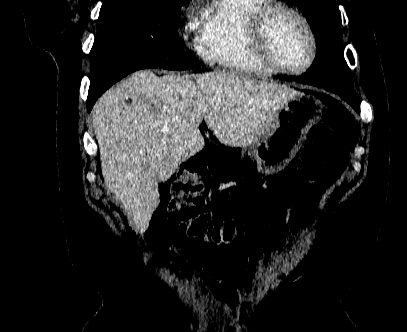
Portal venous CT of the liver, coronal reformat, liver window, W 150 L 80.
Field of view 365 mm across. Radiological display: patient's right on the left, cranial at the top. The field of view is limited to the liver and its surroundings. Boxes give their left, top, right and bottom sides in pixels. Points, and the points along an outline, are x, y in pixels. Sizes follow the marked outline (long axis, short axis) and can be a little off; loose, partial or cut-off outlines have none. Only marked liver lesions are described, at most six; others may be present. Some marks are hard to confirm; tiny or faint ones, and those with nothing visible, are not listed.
Description: This plane shows at least three marked liver lesions. (1) Hypoattenuating lesion, in the liver, at (155, 107). (2) Hypoattenuating lesion, in the left lobe, at (193, 79). (3) Hypoattenuating focal lesion in the liver, at (128, 101). Only its margin lies in this plane. Lesion 1 measures about 75 HU against about 95 HU in the liver around it.
Conclusion: Multiple liver lesions. All are hypoattenuating to the liver.